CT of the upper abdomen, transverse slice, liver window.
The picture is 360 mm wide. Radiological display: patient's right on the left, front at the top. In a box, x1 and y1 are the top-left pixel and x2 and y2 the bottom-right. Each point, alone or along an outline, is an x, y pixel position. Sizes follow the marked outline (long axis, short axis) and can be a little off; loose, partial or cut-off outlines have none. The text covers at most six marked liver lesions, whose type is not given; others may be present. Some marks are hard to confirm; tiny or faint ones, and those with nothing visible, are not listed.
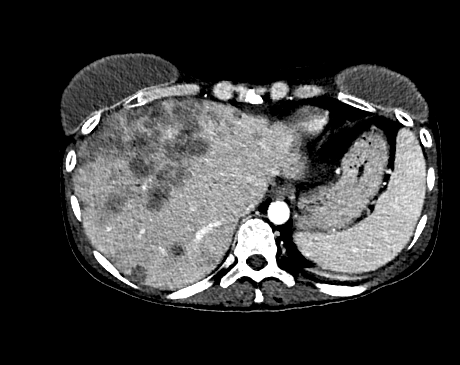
FINDINGS: This slice shows at least six marked areas, which belong to at least five liver lesions. (1a) Large hypoattenuating part, mostly in the right hepatic lobe, at (162, 145). (1b) Hypoattenuating part in the right liver lobe, at (112, 204). (2) Round hypoattenuating lesion, 1.5 x 1.3 cm, in the right hepatic lobe, posteriorly, outline 138,265 142,266 146,271 145,279 140,283 134,282 131,278 132,269. (3) Rounded hypoattenuating focal lesion, 1.1 x 1.0 cm, in the right hepatic lobe, posteriorly, outline 174,244 180,244 183,247 184,251 181,255 174,256 171,253 170,250. (4) Hypoattenuating lesion in the left hepatic lobe, at (295, 147). It is larger on the slices below. (5) Hypoattenuating lesion, in the left hepatic lobe, at (237, 115). It is larger on the slices below. Part 1a's attenuation is about 70 HU; the adjacent liver is about 100 HU. Its outline is notched, as when neighboring lesions touch.
Impression: Multiple liver lesions in both lobes. All are hypoattenuating to the liver.